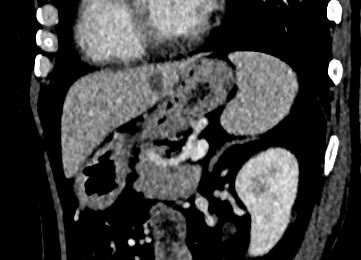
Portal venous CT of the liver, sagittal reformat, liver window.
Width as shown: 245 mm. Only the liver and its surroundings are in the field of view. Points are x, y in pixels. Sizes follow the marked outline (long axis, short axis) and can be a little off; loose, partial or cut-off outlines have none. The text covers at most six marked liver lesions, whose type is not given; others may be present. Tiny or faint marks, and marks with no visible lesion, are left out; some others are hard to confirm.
A poorly enhancing, hypoattenuating focal lesion is seen in the left hepatic lobe; it measures about 15 x 11 mm on this plane. Its attenuation is about 60 HU; the adjacent liver is about 105 HU.